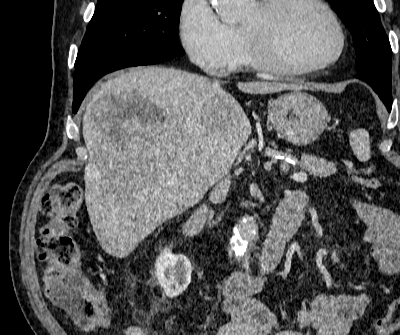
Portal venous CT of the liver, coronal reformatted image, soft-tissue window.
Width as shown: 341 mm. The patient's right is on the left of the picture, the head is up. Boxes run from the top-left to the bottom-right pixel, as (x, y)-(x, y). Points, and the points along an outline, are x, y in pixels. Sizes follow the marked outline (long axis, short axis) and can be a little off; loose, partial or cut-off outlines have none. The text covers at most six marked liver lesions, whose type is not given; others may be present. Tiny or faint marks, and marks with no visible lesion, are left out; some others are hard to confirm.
- Findings: Two focal liver lesions are marked on this plane. (1) Large hypoattenuating lesion in the right hepatic lobe, at (130, 154). (2) Hypoattenuating lesion, 37 by 36 mm, in the left liver lobe, subcapsular, outline (216, 94) (229, 95) (239, 107) (242, 115) (241, 125) (223, 135) (212, 134) (207, 132) (202, 125) (200, 119) (200, 113) (204, 103) (210, 97).
- Appearance: Lesion 1 measures about 70 HU against about 95 HU in the liver around it. It enhances only in part, measuring from about 30 to 105 HU.
- Impression: Two liver lesions in both lobes on this plane.